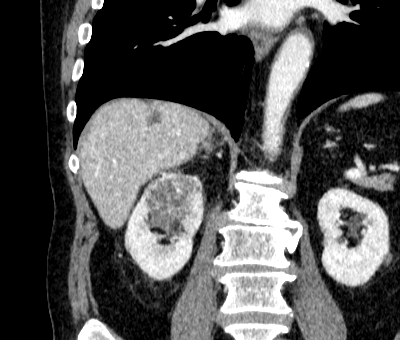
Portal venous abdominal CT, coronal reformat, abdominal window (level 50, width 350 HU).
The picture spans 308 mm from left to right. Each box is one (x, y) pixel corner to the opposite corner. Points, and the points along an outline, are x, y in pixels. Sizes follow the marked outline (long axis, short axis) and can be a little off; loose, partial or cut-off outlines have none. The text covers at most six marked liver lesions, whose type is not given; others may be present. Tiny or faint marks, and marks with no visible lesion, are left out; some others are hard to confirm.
On this image: There is a hypoattenuating lesion in the right lobe, measuring about 11 x 10 mm. It is hypoattenuating to the liver parenchyma by about 85 HU (40 versus 125 HU). It is well defined. Outline: 153,112 158,112 160,114 160,121 153,122 152,124 150,124 148,117.
IMPRESSION: Hypoattenuating lesion, 1.1 cm, in the right lobe.